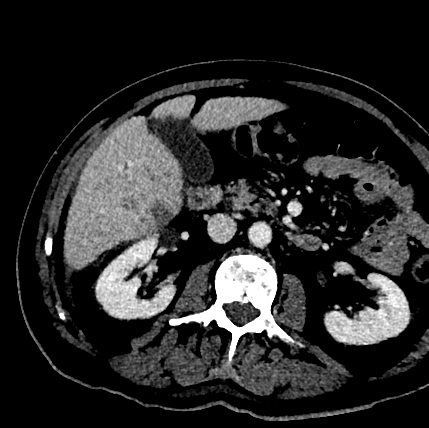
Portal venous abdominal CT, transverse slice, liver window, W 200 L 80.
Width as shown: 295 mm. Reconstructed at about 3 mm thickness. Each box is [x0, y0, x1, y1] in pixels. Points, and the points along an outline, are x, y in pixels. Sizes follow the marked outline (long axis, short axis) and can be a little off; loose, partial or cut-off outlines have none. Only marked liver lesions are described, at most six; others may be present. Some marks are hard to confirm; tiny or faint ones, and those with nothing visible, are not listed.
- Findings: Round hypoattenuating, poorly enhancing focal lesion in the right liver lobe. This slice passes near its lower end.
- Appearance: Its attenuation is about 45 HU; the adjacent liver is about 90 HU.
- Position: (161, 213).
- Impression: Round hypoattenuating, poorly enhancing focal lesion in the right liver lobe on this slice.